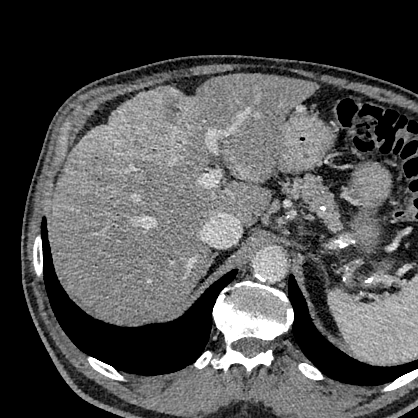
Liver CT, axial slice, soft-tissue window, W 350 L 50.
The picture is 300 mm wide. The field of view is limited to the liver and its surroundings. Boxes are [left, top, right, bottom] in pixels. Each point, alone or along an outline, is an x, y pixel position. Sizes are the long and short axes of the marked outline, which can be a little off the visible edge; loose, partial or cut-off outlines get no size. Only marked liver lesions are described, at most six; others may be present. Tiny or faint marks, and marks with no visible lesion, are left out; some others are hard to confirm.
Description: This slice shows a lesion in the liver, subcapsular. Its attenuation is heterogeneous, from about 25 to 105 HU. It lies at (168, 101).
Impression: Lesion in the liver on this slice.